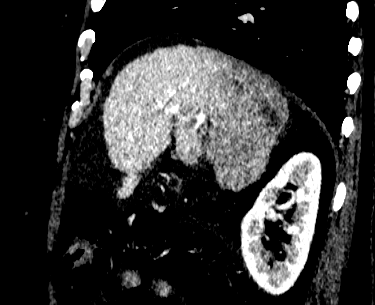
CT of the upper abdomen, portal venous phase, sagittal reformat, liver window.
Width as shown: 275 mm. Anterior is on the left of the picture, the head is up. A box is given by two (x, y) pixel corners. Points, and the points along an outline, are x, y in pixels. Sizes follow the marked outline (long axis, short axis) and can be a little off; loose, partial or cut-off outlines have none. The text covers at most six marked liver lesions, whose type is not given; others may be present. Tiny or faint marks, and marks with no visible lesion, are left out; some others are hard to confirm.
Description: This plane shows a large mass with heterogeneous enhancement in the right lobe. Its values run from about 55 to 115 HU. Its outline is notched, as when neighboring lesions touch. Location on the image: (233, 153).
Conclusion: Large mass with heterogeneous enhancement in the right lobe.